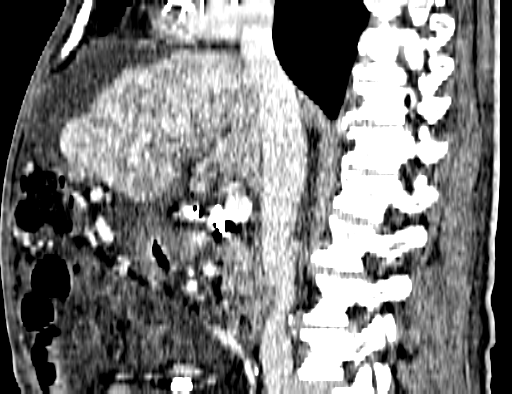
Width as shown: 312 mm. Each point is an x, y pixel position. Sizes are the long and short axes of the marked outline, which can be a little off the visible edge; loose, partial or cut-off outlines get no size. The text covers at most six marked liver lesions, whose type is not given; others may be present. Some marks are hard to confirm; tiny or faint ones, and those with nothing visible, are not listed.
CT of the liver with intravenous contrast, portal venous phase, sagittal reformatted image, liver window.
A large lesion is seen in the left liver lobe. It lies at (142, 120).